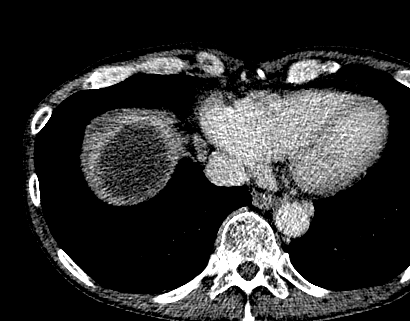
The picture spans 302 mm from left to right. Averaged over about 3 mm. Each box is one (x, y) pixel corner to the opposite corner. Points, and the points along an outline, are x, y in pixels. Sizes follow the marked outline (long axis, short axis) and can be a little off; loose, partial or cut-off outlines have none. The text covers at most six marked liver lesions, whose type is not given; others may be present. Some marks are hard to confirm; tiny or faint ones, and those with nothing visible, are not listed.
CT of the liver, axial slice, liver window.
A large hypoattenuating lesion is seen mostly in the right hepatic lobe, abutting the liver capsule. It is hypoattenuating to the liver parenchyma by about 40 HU (25 versus 65 HU). It lies at (135, 162).